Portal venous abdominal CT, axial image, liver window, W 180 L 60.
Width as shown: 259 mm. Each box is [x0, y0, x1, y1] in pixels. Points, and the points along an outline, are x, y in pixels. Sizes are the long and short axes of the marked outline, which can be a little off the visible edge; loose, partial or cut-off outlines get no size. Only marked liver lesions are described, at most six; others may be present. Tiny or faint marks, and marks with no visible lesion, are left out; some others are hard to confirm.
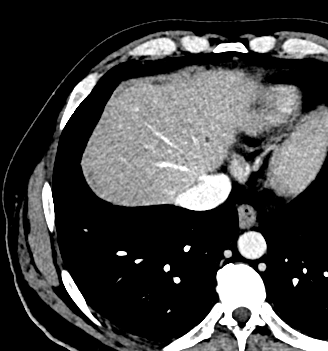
- Findings: Hypoattenuating lesion in the left liver lobe, about 4 mm. At this size it is too small to characterize.
- Position: [205, 137, 208, 141].
- Impression: Hypoattenuating lesion in the left liver lobe, up to 4 mm here.